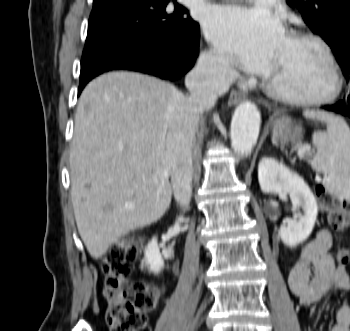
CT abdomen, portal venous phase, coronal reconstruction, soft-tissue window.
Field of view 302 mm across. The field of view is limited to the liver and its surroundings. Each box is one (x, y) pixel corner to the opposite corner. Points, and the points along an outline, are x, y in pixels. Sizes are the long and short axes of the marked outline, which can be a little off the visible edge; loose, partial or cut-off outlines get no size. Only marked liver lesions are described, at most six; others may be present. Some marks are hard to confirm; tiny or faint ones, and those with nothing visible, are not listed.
FINDINGS: Four marked liver lesions are seen on this plane. (1) Round hypoattenuating lesion, 11 x 10 mm, in the right lobe, outline 105,202 111,202 113,204 114,208 112,212 104,212 102,210 102,206. (2) Hypoattenuating lesion, 6 mm, in the right liver lobe, outline 85,104 89,104 90,107 89,110 85,110 84,108. (3) Hypoattenuating focal lesion, 6 mm, in the right lobe, outline 86,183 89,183 90,185 89,189 86,189 85,187. (4) Hypoattenuating lesion, 6 mm, in the right liver lobe, within (79, 197) to (84, 203). Lesions 2, 3 and 4 are too small to characterize. Lesion 1's attenuation is about 80 HU; the adjacent liver is about 110 HU.
IMPRESSION: Multiple liver lesions in the right lobe, up to 1.1 cm here. All are hypoattenuating to the liver.